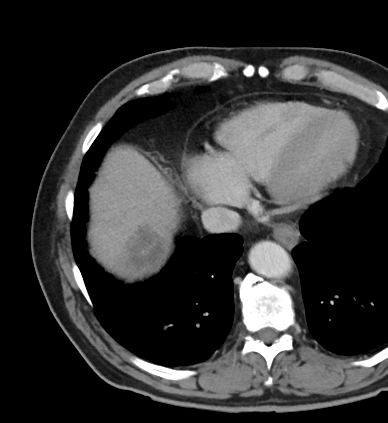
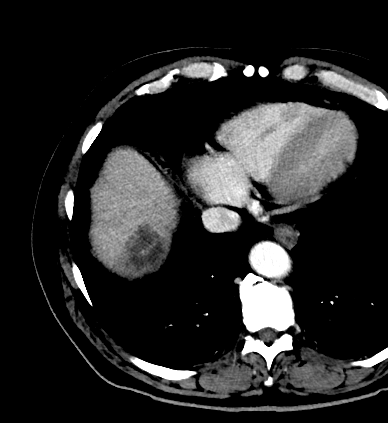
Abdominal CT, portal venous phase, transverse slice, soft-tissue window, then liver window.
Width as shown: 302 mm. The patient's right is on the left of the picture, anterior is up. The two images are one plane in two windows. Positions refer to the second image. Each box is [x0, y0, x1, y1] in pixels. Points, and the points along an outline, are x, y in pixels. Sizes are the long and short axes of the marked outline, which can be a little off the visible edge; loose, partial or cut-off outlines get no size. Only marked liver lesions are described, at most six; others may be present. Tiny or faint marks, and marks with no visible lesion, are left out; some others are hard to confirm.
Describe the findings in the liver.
This slice shows a hypoattenuating, poorly enhancing lesion in the right hepatic lobe.
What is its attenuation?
Its attenuation is about 35 HU; the adjacent liver is about 80 HU.
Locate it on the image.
Position: (145, 246).